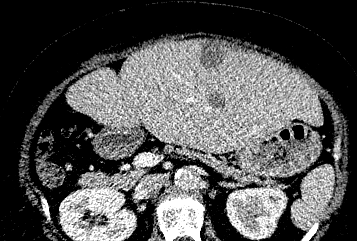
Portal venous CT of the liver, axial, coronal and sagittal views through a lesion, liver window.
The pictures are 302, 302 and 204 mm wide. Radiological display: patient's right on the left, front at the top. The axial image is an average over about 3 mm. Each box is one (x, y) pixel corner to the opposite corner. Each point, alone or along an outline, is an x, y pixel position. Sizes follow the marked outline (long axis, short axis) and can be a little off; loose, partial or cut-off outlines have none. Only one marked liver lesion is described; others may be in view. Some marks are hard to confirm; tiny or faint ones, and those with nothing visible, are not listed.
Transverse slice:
A rounded poorly enhancing, hypoattenuating lesion is seen in the liver; it measures about 26 by 24 mm on this slice. Its attenuation is about 50 HU; the adjacent liver is about 90 HU. Its edge follows 204,41 216,42 225,51 225,56 222,63 216,68 206,68 200,63 199,50 201,43.
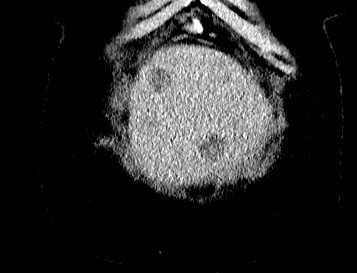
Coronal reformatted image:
25 by 24 mm. Outline: 210,133 216,133 217,135 222,137 225,142 223,153 216,161 208,160 207,158 203,157 200,154 198,147 200,139 209,135.
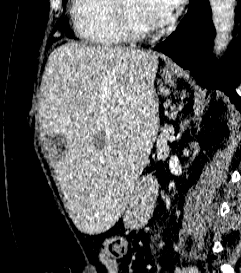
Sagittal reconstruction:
25 by 23 mm. Outline: 52,133 60,133 68,141 67,150 64,156 57,161 50,160 43,153 41,145 41,142 43,139 46,136 51,135.
IMPRESSION: The lesion spans 24 mm transverse, 24 mm anteroposterior and 24 mm craniocaudal, volume about 6.9 mL.